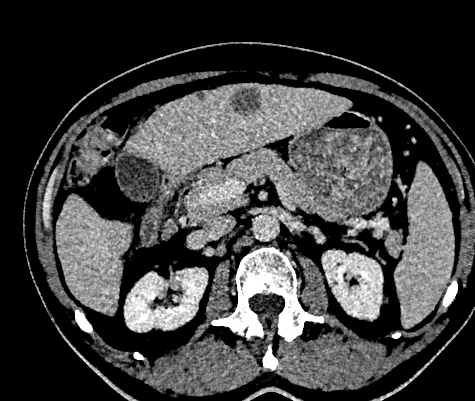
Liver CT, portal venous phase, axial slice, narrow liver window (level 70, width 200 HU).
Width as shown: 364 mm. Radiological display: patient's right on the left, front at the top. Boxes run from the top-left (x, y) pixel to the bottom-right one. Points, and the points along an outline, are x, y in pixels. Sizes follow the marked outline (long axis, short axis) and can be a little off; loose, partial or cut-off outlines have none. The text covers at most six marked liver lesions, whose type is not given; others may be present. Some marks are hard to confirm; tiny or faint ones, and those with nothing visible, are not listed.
Two marked liver lesions are seen on this slice. (1) 2.4 x 2.2 cm round poorly enhancing, hypoattenuating lesion in the left hepatic lobe, outline 242,87 254,87 259,92 260,97 258,108 254,112 245,115 237,112 231,103 231,99 235,92. (2) 0.7 cm hypoattenuating lesion in the left lobe, subcapsular, outline 199,92 202,92 204,94 203,99 199,99 197,97 196,95. Lesion 1 is hypoattenuating to the liver parenchyma by about 50 HU (40 versus 90 HU).